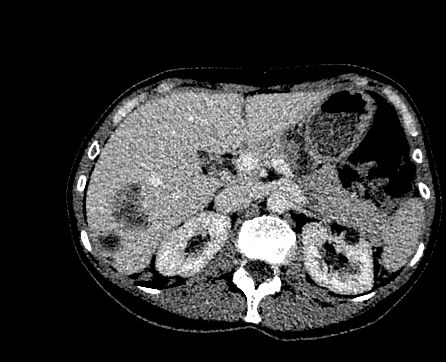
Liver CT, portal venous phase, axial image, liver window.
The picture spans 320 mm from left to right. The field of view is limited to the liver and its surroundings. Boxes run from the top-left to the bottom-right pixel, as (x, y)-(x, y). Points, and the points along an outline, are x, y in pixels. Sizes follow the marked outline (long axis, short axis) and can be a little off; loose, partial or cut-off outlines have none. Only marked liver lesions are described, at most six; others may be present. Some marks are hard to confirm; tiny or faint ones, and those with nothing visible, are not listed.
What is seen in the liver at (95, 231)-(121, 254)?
Hypoattenuating, poorly enhancing lesion in the right lobe, toward the back, about 20 by 18 mm. It is hypoattenuating to the liver parenchyma by about 55 HU (40 versus 95 HU).
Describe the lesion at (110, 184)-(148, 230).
Hypoattenuating mass in the right lobe, about 35 by 29 mm. It is hypoattenuating to the liver parenchyma by about 40 HU (60 versus 100 HU).